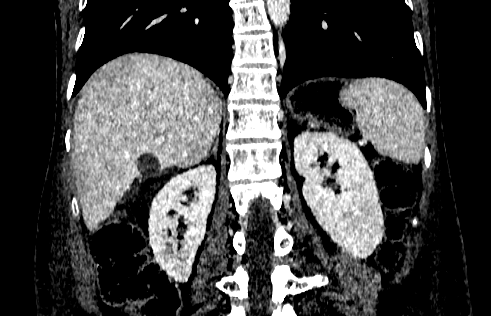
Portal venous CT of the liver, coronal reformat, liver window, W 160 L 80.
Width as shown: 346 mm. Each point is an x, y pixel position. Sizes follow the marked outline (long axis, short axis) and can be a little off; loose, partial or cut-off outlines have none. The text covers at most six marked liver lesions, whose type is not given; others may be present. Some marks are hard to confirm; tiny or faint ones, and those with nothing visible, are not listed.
- Findings: A round hypoattenuating lesion is seen in the right hepatic lobe; it measures about 18 by 16 mm on this plane.
- Appearance: It is hypoattenuating to the liver parenchyma by about 85 HU (30 versus 115 HU). It is well circumscribed.
- Impression: Round hypoattenuating lesion, 1.8 cm, in the right hepatic lobe.